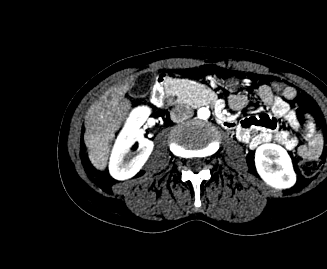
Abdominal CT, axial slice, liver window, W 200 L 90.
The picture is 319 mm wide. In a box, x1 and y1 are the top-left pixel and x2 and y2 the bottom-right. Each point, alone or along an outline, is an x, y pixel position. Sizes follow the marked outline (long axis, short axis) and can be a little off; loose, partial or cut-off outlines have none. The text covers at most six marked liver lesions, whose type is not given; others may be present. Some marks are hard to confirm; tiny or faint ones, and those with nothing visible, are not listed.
- Findings: This slice shows a hypoattenuating lesion in the right hepatic lobe, toward the front. It is larger on the slices above.
- Position: (109, 97).
- Impression: Hypoattenuating lesion in the right hepatic lobe.